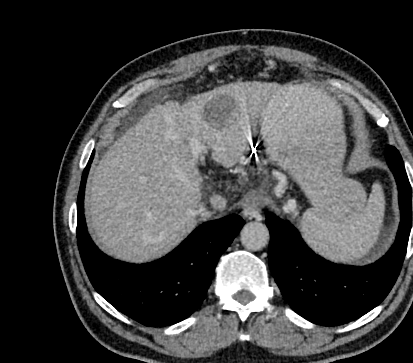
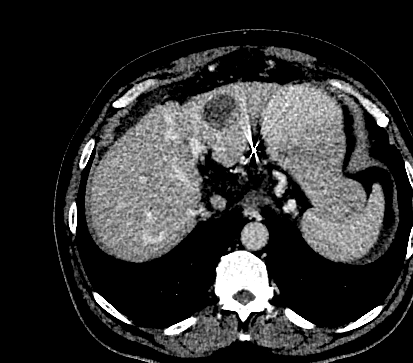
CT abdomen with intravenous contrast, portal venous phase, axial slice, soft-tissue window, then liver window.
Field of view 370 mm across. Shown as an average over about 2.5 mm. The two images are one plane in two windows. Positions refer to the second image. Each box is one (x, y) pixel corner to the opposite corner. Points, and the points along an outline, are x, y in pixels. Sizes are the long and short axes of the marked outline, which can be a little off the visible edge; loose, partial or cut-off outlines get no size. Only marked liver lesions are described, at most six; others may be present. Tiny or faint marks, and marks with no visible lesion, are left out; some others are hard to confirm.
This slice shows a poorly enhancing, hypoattenuating mass in the liver, about 3.3 x 3.0 cm. Its attenuation is about 40 HU; the adjacent liver is about 90 HU. Its edge follows 222,94 228,95 234,99 237,106 238,115 235,121 229,126 222,129 217,129 209,125 204,120 202,113 204,106 208,101 217,95.